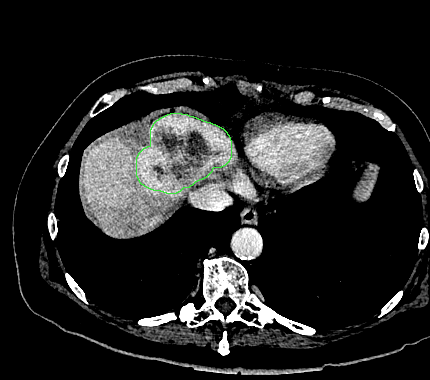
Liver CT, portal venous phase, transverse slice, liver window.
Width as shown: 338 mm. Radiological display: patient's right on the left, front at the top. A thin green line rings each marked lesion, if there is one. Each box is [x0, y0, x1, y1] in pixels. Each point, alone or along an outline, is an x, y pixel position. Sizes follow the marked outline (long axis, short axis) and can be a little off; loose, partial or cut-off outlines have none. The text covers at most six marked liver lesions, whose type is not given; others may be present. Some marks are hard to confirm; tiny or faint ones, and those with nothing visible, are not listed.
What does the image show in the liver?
Ovoid lesion in the liver, about 7.8 x 5.7 cm.
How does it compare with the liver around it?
It enhances only in part, measuring from about 35 to 145 HU.